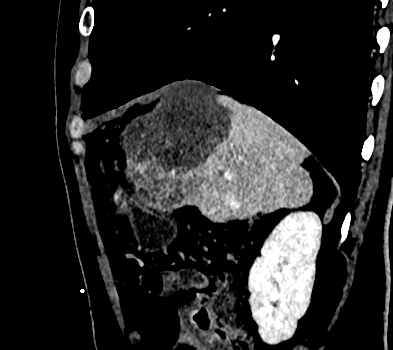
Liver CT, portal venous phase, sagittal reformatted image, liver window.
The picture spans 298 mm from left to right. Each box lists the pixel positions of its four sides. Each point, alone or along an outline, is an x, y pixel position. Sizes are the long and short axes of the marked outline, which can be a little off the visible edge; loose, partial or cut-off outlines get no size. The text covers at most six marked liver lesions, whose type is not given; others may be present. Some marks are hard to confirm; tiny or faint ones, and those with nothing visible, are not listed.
Hypoattenuating mass mostly in the right hepatic lobe, subcapsular, about 102 x 63 mm. Its attenuation is about 45 HU; the adjacent liver is about 110 HU. It is partially enhancing, ranging from about 25 to 85 HU. Outline: (187, 82) (210, 88) (218, 101) (229, 108) (231, 114) (227, 135) (203, 163) (185, 174) (185, 178) (194, 186) (189, 196) (171, 207) (145, 205) (140, 201) (137, 186) (128, 173) (129, 153) (123, 143) (123, 136) (135, 120) (156, 111) (166, 101) (172, 87).